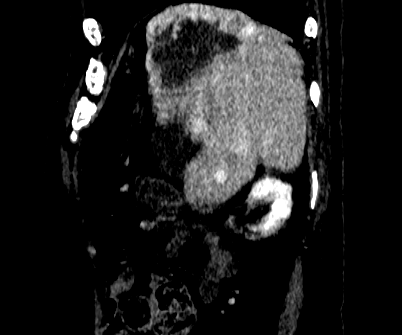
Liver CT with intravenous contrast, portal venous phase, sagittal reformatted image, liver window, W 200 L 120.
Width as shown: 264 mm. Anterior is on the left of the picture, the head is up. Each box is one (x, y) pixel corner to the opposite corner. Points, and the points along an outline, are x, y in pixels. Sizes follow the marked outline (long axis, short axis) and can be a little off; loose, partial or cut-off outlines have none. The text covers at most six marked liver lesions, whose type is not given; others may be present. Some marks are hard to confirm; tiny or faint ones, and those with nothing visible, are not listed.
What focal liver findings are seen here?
This plane shows a large lobulated hypoattenuating mass mostly in the right hepatic lobe.
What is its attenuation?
It measures about 55 HU against about 125 HU in the liver around it. It is partially enhancing, ranging from about 25 to 155 HU. It could be a cluster of lesions or two adjacent lesions that have merged.
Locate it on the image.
It lies at (188, 38).